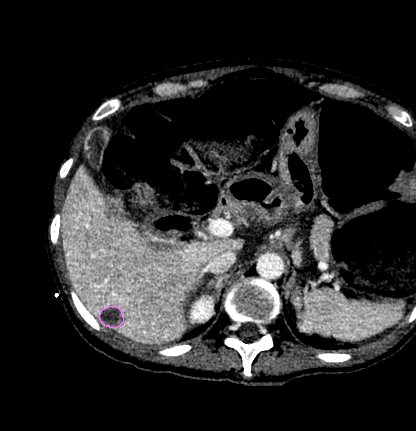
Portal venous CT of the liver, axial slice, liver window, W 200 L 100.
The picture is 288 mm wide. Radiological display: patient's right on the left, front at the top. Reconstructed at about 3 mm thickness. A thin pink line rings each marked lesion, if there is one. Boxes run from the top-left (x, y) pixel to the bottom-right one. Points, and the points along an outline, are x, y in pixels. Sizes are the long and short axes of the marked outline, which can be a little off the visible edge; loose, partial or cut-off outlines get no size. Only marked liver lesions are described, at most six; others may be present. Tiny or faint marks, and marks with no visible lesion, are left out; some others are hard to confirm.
- Findings: Rounded hypoattenuating, poorly enhancing lesion in the right lobe, posteriorly, about 16 by 14 mm.
- Appearance: Its attenuation is about 45 HU; the adjacent liver is about 130 HU.
- Impression: Rounded hypoattenuating, poorly enhancing lesion in the right lobe, up to 1.6 cm here.